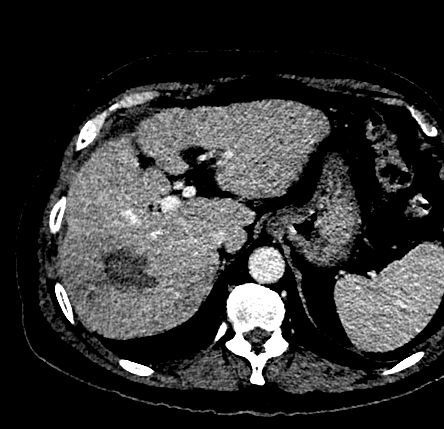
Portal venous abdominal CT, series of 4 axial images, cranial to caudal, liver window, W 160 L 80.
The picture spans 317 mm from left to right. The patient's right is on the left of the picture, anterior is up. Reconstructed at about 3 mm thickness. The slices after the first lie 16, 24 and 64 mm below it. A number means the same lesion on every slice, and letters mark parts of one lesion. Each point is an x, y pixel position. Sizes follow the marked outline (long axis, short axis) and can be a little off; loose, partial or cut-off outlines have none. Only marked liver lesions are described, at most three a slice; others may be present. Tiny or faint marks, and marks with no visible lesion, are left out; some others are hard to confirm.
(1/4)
This slice shows two marked areas that join into one lesion outside it. (1a) 43 by 29 mm hypoattenuating, poorly enhancing part in the right lobe, at (123, 269). (1b) Hypoattenuating part, 5 mm, in the right lobe, toward the back, at (90, 295). Part 1a's attenuation is about 40 HU; the adjacent liver is about 80 HU.
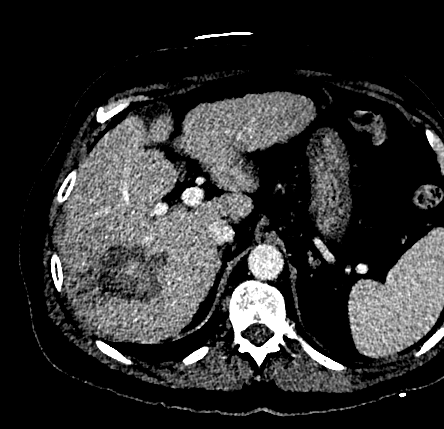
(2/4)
(1) Large hypoattenuating lesion in the right liver lobe. It measures about 50 HU against about 85 HU in the liver around it. It enhances only in part, measuring from about 15 to 80 HU. It lies at (128, 272).
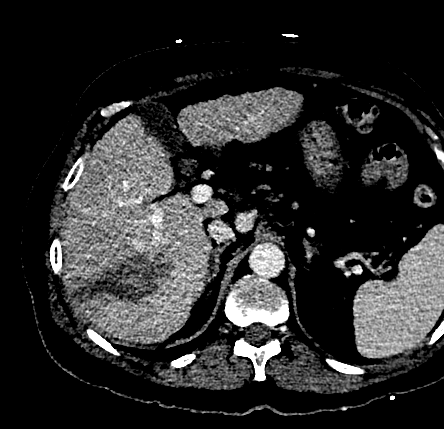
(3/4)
(1) Hypoattenuating, poorly enhancing mass in the right hepatic lobe, about 74 by 33 mm. It measures about 45 HU against about 85 HU in the liver around it.
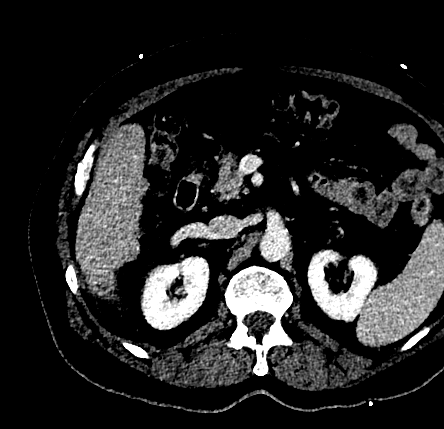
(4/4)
(1) This slice shows a hypoattenuating, poorly enhancing focal lesion in the right hepatic lobe, toward the back. It is larger on the slices above. It measures about 55 HU against about 85 HU in the liver around it. It lies at (104, 288).
IMPRESSION: Marked liver lesions in the right lobe, with areas that join one another between slices.